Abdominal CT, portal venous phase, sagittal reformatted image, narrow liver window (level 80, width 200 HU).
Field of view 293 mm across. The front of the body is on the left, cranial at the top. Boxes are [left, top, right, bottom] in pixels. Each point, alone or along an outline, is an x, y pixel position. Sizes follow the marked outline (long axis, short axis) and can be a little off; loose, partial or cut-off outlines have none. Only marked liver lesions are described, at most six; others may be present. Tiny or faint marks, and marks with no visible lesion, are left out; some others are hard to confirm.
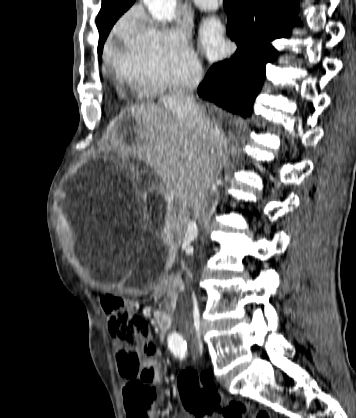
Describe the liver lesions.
Two focal liver lesions are marked on this plane. (1) Large hypoattenuating lesion, mostly in the left hepatic lobe, at (119, 206). (2) Hypoattenuating, poorly enhancing lesion, 28 x 21 mm, in the left hepatic lobe, within [115, 114, 139, 145].
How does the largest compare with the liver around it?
Lesion 1's attenuation is about 30 HU; the adjacent liver is about 85 HU.